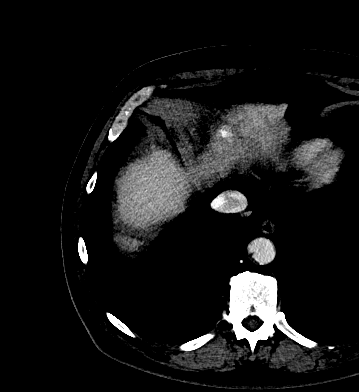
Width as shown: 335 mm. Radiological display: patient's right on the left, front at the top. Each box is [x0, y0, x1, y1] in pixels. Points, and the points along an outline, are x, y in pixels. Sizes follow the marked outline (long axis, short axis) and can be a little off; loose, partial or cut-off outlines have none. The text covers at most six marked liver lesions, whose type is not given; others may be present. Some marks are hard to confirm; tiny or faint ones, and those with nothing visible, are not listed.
Portal venous abdominal CT, axial slice, liver window, W 160 L 110.
- Findings: This slice shows a hyperattenuating focal lesion in the left liver lobe. This slice passes near its upper end.
- Appearance: It measures about 155 HU against about 95 HU in the liver around it.
- Position: (225, 131).
- Impression: Hyperattenuating focal lesion in the left liver lobe.